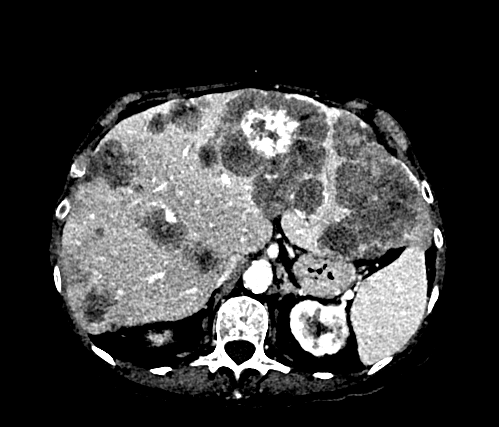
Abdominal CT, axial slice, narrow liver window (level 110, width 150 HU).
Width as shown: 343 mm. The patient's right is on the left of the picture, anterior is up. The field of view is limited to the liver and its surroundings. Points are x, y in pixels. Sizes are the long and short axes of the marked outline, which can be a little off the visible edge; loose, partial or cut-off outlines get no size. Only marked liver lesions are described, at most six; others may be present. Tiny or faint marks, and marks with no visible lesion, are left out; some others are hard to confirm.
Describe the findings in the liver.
This slice shows six marked areas, which belong to three liver lesions. (1a) Heterogeneous part mainly in the left lobe, 154 x 88 mm overall, at (279, 142). (1b) Lobulated hypoattenuating part in the liver, 68 x 21 mm overall, at (163, 231). (1c) Rounded hypoattenuating part, 36 x 35 mm, mostly in the right hepatic lobe, at (110, 162). (1d) Lobulated hypoattenuating part mainly in the left lobe, 43 x 23 mm overall, at (186, 114). (2) 24 x 19 mm hypoattenuating lesion in the right liver lobe, posteriorly, at (95, 304). (3) Hypoattenuating lesion, 5 mm, in the right hepatic lobe, at (99, 231). Lesion 3 is too small to characterize.
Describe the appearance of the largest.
Part 1a is heterogeneous, ranging from about 65 to 185 HU. Its outline is notched, as when neighboring lesions touch.